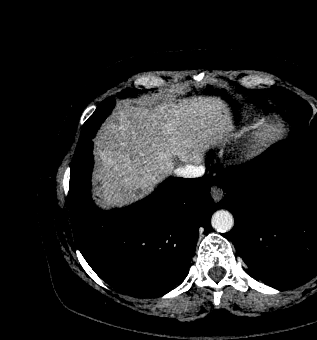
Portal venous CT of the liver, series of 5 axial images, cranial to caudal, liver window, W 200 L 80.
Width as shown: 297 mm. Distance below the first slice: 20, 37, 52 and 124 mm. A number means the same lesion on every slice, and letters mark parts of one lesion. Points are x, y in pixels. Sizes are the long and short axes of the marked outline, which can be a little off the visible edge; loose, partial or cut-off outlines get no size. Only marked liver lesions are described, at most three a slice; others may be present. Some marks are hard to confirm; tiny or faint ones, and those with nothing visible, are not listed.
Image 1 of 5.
This slice shows at least two marked liver lesions. (1) 13 by 9 mm hypoattenuating, poorly enhancing lesion in the liver, at (175, 161). (2) Hypoattenuating lesion, 6 mm, in the right hepatic lobe, at (138, 192). Lesion 2 is too small to characterize. Lesion 1 is hypoattenuating to the liver parenchyma by about 45 HU (55 versus 100 HU).
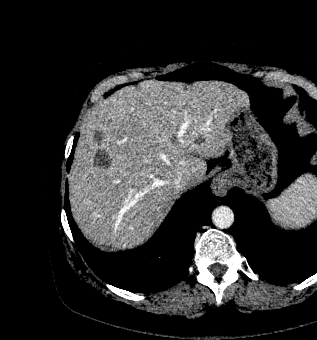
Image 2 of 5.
Five marked liver lesions are seen on this slice. (3) Hypoattenuating, poorly enhancing lesion, 19 by 17 mm, in the right hepatic lobe, at (102, 159). (4) Poorly enhancing, hypoattenuating focal lesion, 10 by 8 mm, in the left hepatic lobe, at (200, 140). (5) 8 mm hypoattenuating lesion in the right liver lobe, at (98, 135). At this size, lesion 5 is too small to characterize. Lesion 3 is hypoattenuating to the liver parenchyma by about 55 HU (40 versus 95 HU).
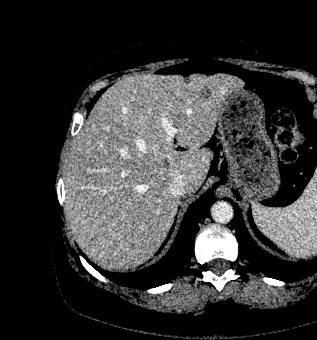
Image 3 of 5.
At least two marked liver lesions are seen on this slice. (6) Rounded poorly enhancing, hypoattenuating lesion, 12 by 10 mm, in the left lobe, at (205, 93). (7) 8 by 6 mm hypoattenuating lesion in the liver, at (166, 163). At this size, lesion 7 is too small to characterize. Lesion 6 measures about 60 HU against about 95 HU in the liver around it.
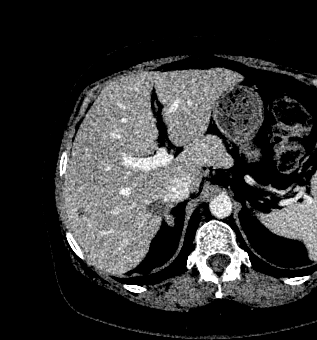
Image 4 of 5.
Two focal liver lesions are marked on this slice. (8) 17 by 14 mm hypoattenuating, poorly enhancing focal lesion in the right hepatic lobe, at (156, 207). (9) 7 mm hypoattenuating focal lesion in the right liver lobe, at (81, 211). At this size, lesion 9 is too small to characterize. Lesion 8 measures about 50 HU against about 95 HU in the liver around it.
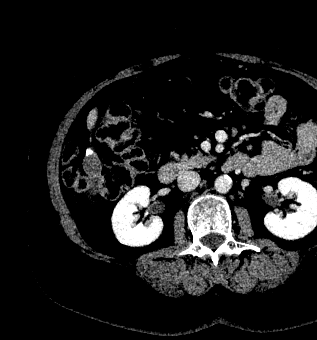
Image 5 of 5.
(10) This slice shows a lesion in the right liver lobe, about 22 by 17 mm. Location on the image: (93, 165).
Summary: The scan holds more than 15 marked liver lesions in both lobes. The largest spans 17 mm transverse, 22 mm anteroposterior and 23 mm craniocaudal, volume about 4.4 mL.